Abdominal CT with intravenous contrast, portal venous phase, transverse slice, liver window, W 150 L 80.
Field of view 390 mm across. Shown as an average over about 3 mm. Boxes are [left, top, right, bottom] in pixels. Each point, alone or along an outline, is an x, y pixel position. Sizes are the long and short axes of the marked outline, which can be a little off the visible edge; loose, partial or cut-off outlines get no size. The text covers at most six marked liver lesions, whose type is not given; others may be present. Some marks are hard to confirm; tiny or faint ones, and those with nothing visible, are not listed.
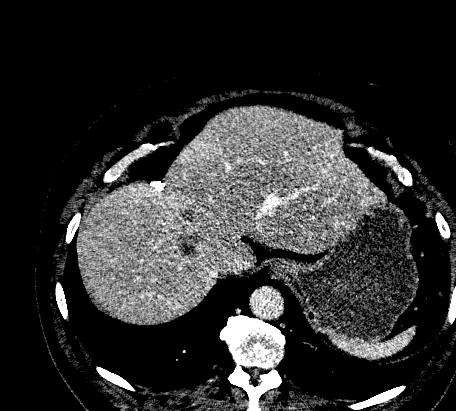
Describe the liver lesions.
One marked liver lesion appears as two separate parts on this slice. (1a) Poorly enhancing, hypoattenuating part, in the liver, at (186, 245). This slice passes near its lower end. (1b) Hypoattenuating part, in the liver, at (187, 215). This slice passes near its lower end.
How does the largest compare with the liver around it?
Part 1a's attenuation is about 50 HU; the adjacent liver is about 95 HU.